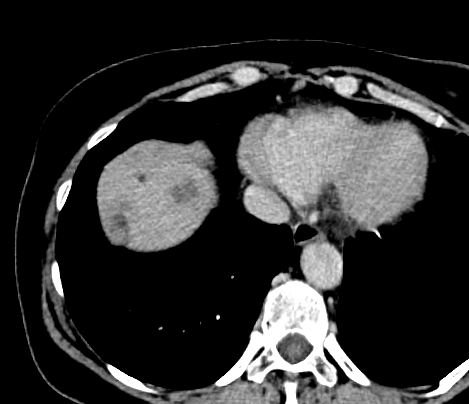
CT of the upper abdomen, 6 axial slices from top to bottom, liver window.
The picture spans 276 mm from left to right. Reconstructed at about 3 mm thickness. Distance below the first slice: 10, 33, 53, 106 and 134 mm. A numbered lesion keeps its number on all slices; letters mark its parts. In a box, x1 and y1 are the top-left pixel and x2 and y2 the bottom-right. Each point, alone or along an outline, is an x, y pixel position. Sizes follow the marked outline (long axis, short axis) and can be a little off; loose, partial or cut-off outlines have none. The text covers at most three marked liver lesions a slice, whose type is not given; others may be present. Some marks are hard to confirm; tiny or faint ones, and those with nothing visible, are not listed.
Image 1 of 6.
Three focal liver lesions are marked on this slice. (1) Hypoattenuating lesion in the right hepatic lobe, at (120, 211). (2) 17 x 14 mm hypoattenuating lesion in the right liver lobe, within x1=170 y1=180 x2=198 y2=203. (3) 6 mm hypoattenuating lesion in the right lobe, within x1=137 y1=173 x2=146 y2=182. At this size, lesion 3 is too small to characterize. Lesion 1 is hypoattenuating to the liver parenchyma by about 25 HU (50 versus 75 HU).
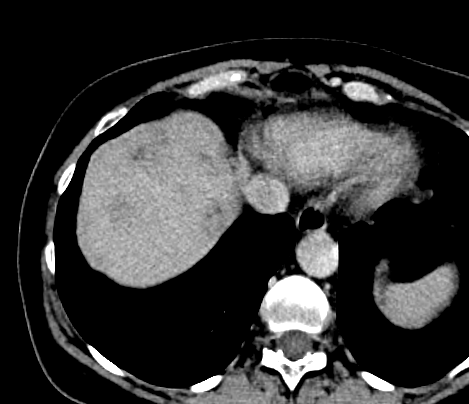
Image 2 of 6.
Four focal liver lesions are marked on this slice. (4) Mildly hypoattenuating focal lesion mainly in the right lobe, subcapsular, at (147, 145). It is larger on the slices below. (5) Hypoattenuating lesion, in the liver, subcapsular, at (215, 220). (1) 14 x 14 mm round slightly hypoattenuating lesion in the right lobe, within x1=109 y1=197 x2=131 y2=220. Lesion 4 is hypoattenuating to the liver parenchyma by about 15 HU (60 versus 75 HU).
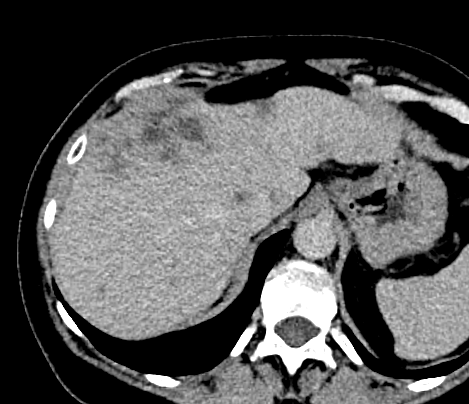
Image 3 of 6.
Three marked liver lesions are seen on this slice. (4) Large lobulated hypoattenuating mass mostly in the right hepatic lobe, at (165, 133). It is larger on the slices below. (6) 13 x 9 mm oval hypoattenuating lesion in the left lobe, abutting the liver capsule, within x1=254 y1=100 x2=274 y2=116. (7) Hypoattenuating lesion, 8 mm, in the liver, within x1=235 y1=192 x2=248 y2=204. Lesion 7 is too small to characterize. Lesion 4's attenuation is about 50 HU; the adjacent liver is about 70 HU. Its attenuation is heterogeneous, from about 20 to 75 HU.
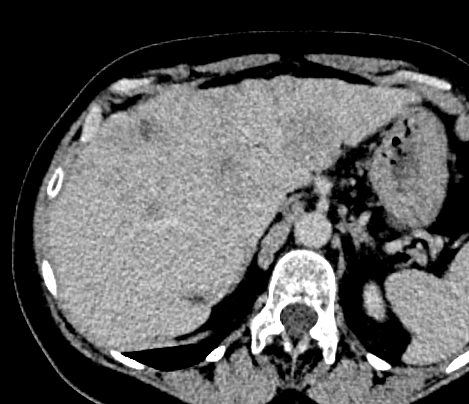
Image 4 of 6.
This slice shows at least five marked liver lesions. (8) 32 x 31 mm rounded mildly hypoattenuating lesion mainly in the left lobe, within x1=284 y1=110 x2=335 y2=160. (9) Slightly hypoattenuating lesion in the liver, at (224, 165). (4) Hypoattenuating lesion, in the right hepatic lobe, toward the front, at (148, 129). It is larger on the slices below. Lesion 8's attenuation is about 65 HU; the adjacent liver is about 80 HU.
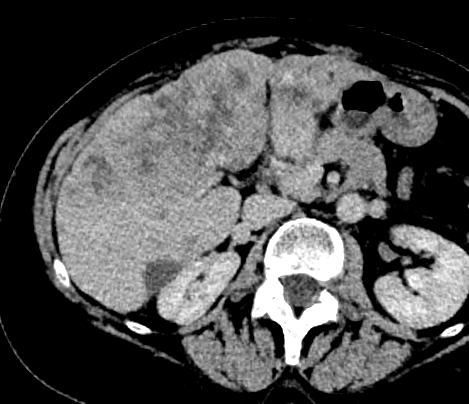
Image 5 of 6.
There are at least three marked areas on this slice; they are parts of at least two liver lesions. (4a) Large hypoattenuating part, mainly in the right lobe, at (214, 110). (4b) Heterogeneous part, in the left liver lobe, subcapsular, at (297, 89). (10) 5 mm hypoattenuating lesion in the right lobe, within x1=158 y1=210 x2=165 y2=218. Lesion 10 is too small to characterize. Part 4a's attenuation is about 55 HU; the adjacent liver is about 75 HU.
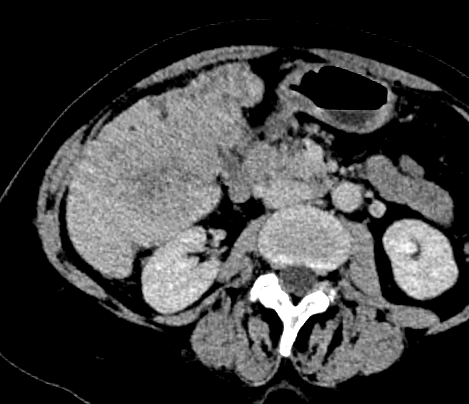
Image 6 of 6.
(4) There is a mildly hypoattenuating lesion in the right liver lobe. This slice passes near its lower end. It measures about 60 HU against about 75 HU in the liver around it. It lies at (160, 191).
Summary: The scan holds more than 15 marked liver lesions in both lobes.